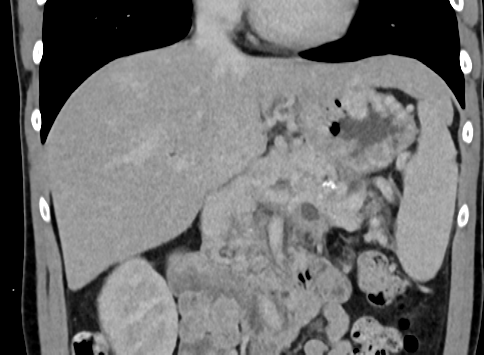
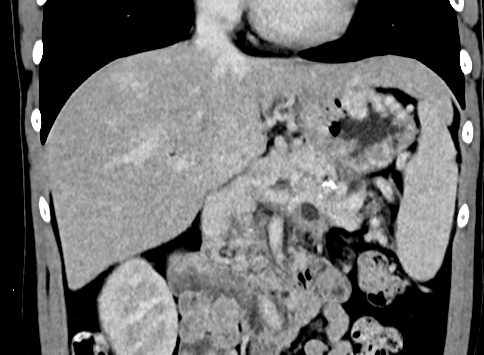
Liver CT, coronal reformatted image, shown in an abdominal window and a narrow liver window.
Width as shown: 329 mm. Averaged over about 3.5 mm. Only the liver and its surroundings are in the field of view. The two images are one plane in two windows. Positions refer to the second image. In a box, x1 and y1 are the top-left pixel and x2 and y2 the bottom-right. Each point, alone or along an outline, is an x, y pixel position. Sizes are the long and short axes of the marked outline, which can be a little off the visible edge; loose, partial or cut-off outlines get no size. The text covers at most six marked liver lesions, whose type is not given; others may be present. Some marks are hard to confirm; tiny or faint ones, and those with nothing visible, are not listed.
Findings: A faintly hyperattenuating lesion is seen in the right lobe. It measures about 100 HU against about 85 HU in the liver around it. It lies at (127, 79).
Summary: Faintly hyperattenuating lesion in the right lobe.